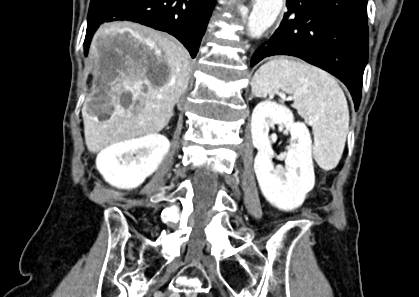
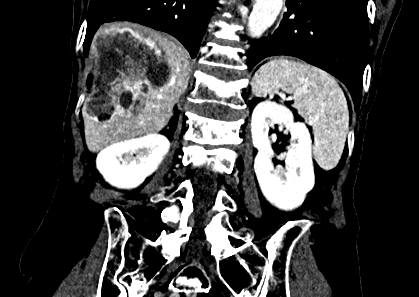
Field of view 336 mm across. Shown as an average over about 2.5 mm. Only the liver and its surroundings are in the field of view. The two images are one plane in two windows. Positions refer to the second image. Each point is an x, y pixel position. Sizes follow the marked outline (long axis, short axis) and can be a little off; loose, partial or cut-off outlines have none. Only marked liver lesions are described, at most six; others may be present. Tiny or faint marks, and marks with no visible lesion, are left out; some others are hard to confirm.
CT abdomen, coronal reformat, soft-tissue window, then liver window.
Findings: This plane shows a hypoattenuating mass lesion in the right hepatic lobe, about 76 x 70 mm. Its attenuation is about 60 HU; the adjacent liver is about 135 HU. It is heterogeneous, ranging from about 25 to 135 HU.
IMPRESSION: Hypoattenuating mass lesion in the right hepatic lobe, up to 7.6 cm here.